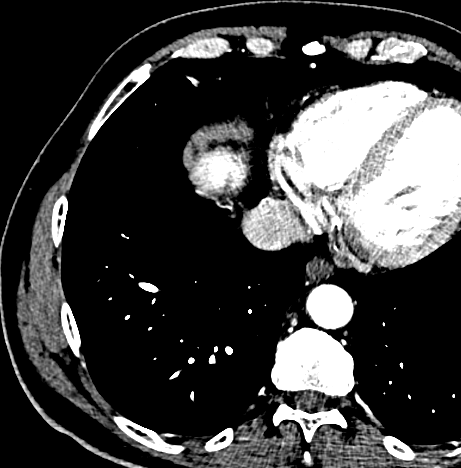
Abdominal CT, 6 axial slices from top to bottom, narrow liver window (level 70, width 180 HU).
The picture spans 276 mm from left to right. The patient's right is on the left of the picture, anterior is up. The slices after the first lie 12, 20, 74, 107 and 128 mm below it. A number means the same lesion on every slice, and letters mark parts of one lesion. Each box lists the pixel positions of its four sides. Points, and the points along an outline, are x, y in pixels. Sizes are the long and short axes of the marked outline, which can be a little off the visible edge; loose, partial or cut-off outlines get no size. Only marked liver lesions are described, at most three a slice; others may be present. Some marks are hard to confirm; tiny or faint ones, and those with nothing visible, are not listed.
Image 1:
(1) This slice shows a lesion in the liver, subcapsular. This slice passes near its upper end. It is heterogeneous. Location on the image: (215, 172).
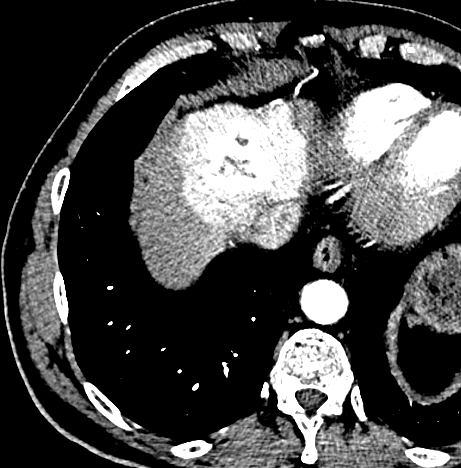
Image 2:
(1) A round hyperattenuating mass is seen in the liver, subcapsular; it measures about 89 by 77 mm on this slice. Its attenuation is about 165 HU; the adjacent liver is about 80 HU. Its attenuation is heterogeneous. Position: left=177, top=98, right=305, bottom=227.
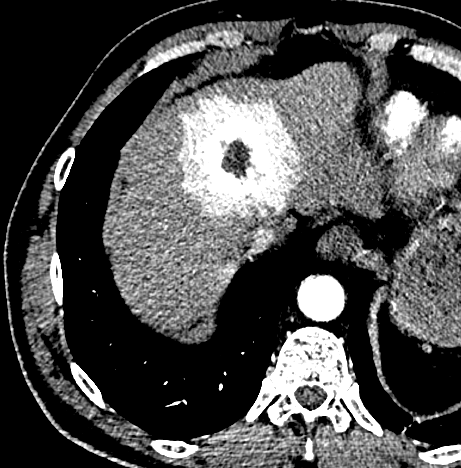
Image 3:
(1) There is a round heterogeneous lesion in the liver, measuring about 77 by 70 mm. Its bounding box is left=180, top=99, right=301, bottom=219.
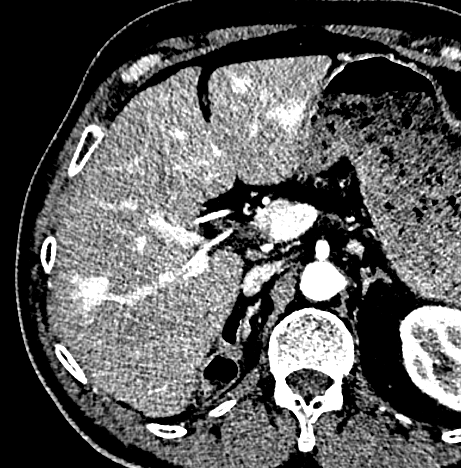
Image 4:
This slice shows three marked liver lesions. (2) Hyperattenuating focal lesion, in the right hepatic lobe, at (91, 289). This slice passes near its lower end. (3) Hyperattenuating lesion, in the left liver lobe, at (290, 117). (4) Hyperattenuating lesion, 8 mm, in the left lobe, within left=236, top=81, right=247, bottom=92. Lesion 4 is too small to characterize.
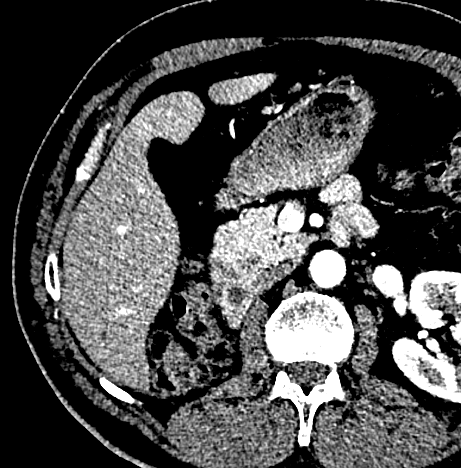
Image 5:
No marked lesion here.
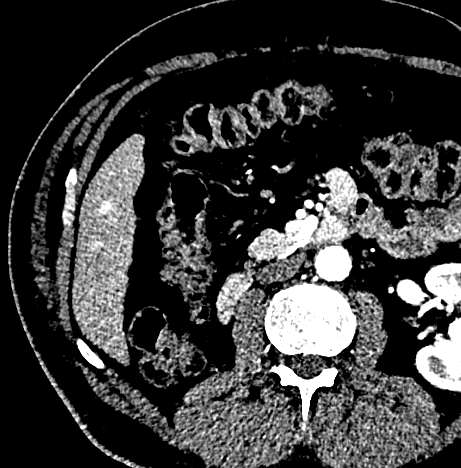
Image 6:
(5) Hyperattenuating lesion in the right lobe. This slice passes near its upper end. Position: (105, 207).
Impression: These slices show five marked liver lesions in both lobes.